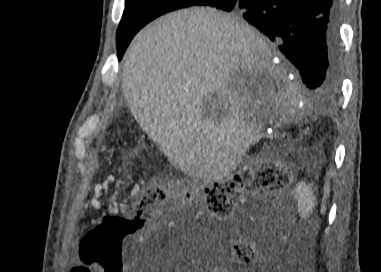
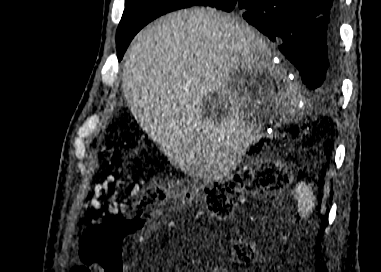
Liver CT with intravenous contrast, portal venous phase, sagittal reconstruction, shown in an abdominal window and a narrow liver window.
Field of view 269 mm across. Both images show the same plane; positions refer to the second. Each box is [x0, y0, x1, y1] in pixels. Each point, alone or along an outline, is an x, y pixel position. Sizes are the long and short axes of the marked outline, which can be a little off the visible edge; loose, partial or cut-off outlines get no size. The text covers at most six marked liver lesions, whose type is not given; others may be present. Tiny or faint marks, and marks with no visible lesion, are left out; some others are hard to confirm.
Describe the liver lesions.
Large poorly enhancing, hypoattenuating lesion in the right lobe.
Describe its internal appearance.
It measures about 45 HU against about 80 HU in the liver around it. It could be a cluster of lesions or two adjacent lesions that have merged.
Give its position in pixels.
It lies at (259, 90).